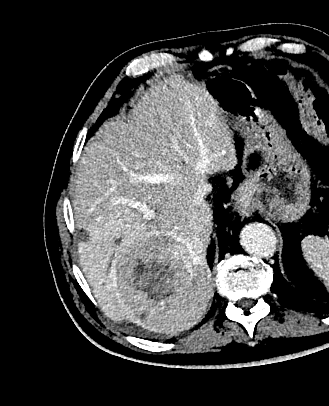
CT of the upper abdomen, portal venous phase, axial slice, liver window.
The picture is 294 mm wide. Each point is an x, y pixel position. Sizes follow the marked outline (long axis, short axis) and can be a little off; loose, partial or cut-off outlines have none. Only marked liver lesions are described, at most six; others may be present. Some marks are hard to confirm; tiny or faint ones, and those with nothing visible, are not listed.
Description: Two marked liver lesions are seen on this slice. (1) Large mildly hypoattenuating mass, in the right liver lobe, at (157, 279). (2) 13 x 12 mm hypoattenuating lesion in the right hepatic lobe, at (82, 235). Lesion 1's attenuation is about 75 HU; the adjacent liver is about 90 HU.
Summary: Multiple liver lesions in the right lobe.